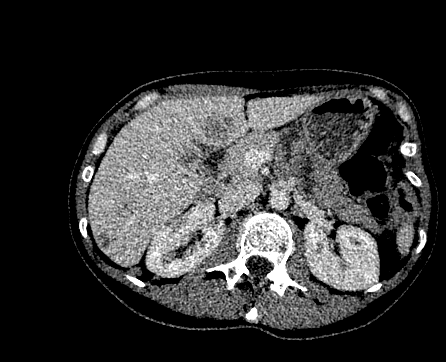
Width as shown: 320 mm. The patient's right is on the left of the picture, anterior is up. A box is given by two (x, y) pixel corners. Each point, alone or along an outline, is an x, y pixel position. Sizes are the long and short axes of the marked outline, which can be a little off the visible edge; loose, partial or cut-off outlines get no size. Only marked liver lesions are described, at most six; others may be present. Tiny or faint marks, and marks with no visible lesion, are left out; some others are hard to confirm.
Portal venous CT of the liver, transverse slice, narrow liver window (level 80, width 160 HU).
Description: There are four marked areas on this slice; they are parts of two liver lesions. (1a) 23 x 21 mm round hypoattenuating part in the liver, within (202, 115)-(232, 142). (1b) 15 x 13 mm hypoattenuating part in the liver, within (180, 146)-(198, 165). (2a) Hypoattenuating part, in the right liver lobe, posteriorly, at (105, 241). It is larger on the slices above. (2b) Hypoattenuating part, in the right lobe, at (126, 206). This slice passes near its lower end. Part 1a measures about 75 HU against about 100 HU in the liver around it.
Impression: Multiple liver lesions, up to 2.3 cm here. All are hypoattenuating to the liver.